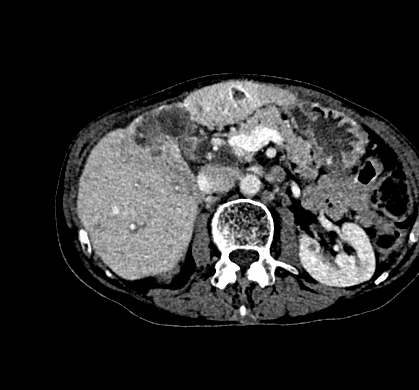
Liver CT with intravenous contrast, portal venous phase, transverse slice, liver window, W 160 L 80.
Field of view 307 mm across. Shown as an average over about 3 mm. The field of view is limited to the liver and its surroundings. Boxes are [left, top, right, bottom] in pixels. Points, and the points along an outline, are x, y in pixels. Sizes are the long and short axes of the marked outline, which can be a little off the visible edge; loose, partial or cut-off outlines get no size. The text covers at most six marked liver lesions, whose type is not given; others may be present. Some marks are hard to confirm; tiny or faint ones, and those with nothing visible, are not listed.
- Findings: This slice shows at least two marked liver lesions. (1) Ovoid hypoattenuating, poorly enhancing lesion, 45 x 30 mm, in the liver, within [134, 106, 192, 152]. (2) 10 x 8 mm hypoattenuating, poorly enhancing focal lesion in the left liver lobe, within [233, 88, 244, 99].
- Appearance: Lesion 1 measures about 55 HU against about 95 HU in the liver around it.
- Impression: Multiple liver lesions, up to 4.5 cm here.